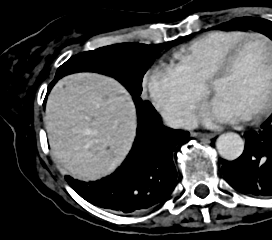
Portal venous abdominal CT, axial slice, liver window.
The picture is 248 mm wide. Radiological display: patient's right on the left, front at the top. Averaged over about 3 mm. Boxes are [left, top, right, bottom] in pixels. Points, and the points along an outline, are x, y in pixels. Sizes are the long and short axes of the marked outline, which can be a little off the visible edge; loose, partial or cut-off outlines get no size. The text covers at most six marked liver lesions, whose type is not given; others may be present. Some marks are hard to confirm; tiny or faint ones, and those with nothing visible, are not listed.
{"findings": "Two marked liver lesions are seen on this slice. (1) 0.4 cm hypoattenuating focal lesion in the right lobe, within [62, 84, 64, 87]. (2) Hypoattenuating focal lesion in the right liver lobe, at (108, 147). This slice passes near its upper end. At this size, lesion 1 is too small to characterize.", "impression": "Two liver lesions in the right lobe, the largest 4 mm on this slice."}